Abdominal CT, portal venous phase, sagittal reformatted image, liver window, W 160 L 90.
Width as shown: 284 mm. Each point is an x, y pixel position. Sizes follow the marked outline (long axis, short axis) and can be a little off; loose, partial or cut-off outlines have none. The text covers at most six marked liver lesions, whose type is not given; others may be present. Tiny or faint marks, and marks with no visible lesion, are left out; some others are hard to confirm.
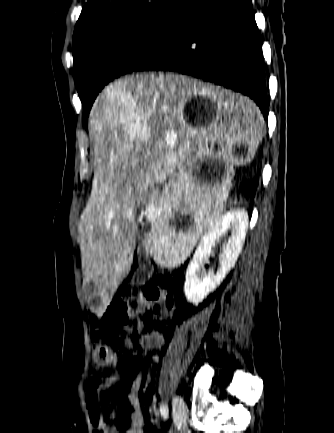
On this image: This plane shows six marked liver lesions. (1) Poorly enhancing, hypoattenuating lesion in the right hepatic lobe, posteriorly, 40 x 31 mm overall, at (209, 171). (2) 31 x 29 mm rounded hypoattenuating lesion in the right lobe, at (200, 111). (3) Round hypoattenuating, poorly enhancing focal lesion, 24 x 22 mm, in the right liver lobe, at (182, 222). (4) Lobulated hypoattenuating lesion in the liver, 27 x 19 mm overall, at (92, 290). (5) Hyperattenuating lesion, in the liver, at (134, 122). (6) 16 x 15 mm rounded hypoattenuating, poorly enhancing lesion in the right lobe, posteriorly, at (240, 151). Lesion 1 is hypoattenuating to the liver parenchyma by about 55 HU (50 versus 105 HU). It could be a cluster of lesions or two adjacent lesions that have merged.
IMPRESSION: Multiple liver lesions.